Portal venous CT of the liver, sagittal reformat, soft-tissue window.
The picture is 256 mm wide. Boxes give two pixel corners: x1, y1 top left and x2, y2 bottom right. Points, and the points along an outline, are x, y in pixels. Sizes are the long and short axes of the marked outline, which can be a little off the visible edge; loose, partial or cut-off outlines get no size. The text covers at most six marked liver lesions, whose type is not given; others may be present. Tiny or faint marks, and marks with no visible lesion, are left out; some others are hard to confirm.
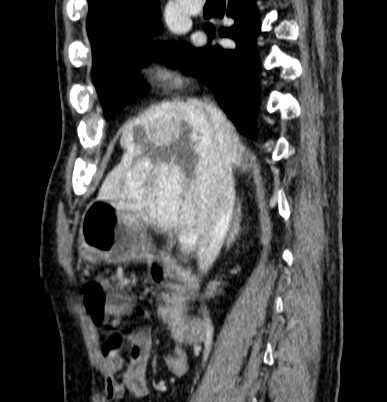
On this image: This plane shows a large lobulated heterogeneously enhancing lesion in the liver. It ranges from about 40 to 175 HU. It may consist of adjoining lesions. It lies at (167, 163).
Conclusion: Large lobulated heterogeneously enhancing lesion in the liver.